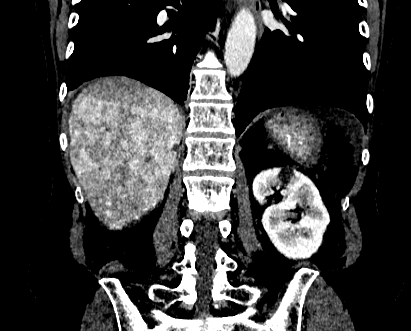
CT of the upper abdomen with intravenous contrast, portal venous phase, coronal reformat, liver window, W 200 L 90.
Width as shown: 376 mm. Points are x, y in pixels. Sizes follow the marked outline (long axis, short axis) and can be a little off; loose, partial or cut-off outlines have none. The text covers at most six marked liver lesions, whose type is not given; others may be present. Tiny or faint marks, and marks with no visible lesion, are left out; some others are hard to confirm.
- Findings: This plane shows at least six marked areas, which belong to at least two liver lesions. (1a) Large lobulated slightly hypoattenuating part, in the right liver lobe, at (125, 197). (1b) Faintly hyperattenuating part in the right lobe, at (95, 115). (1c) Hypoattenuating part, mainly in the right lobe, at (155, 130). (1d) Hypoattenuating part in the right hepatic lobe, at (125, 119). (1e) Ovoid hypoattenuating part, 18 by 14 mm, in the right hepatic lobe, at (99, 152). (2) Hypoattenuating lesion, 7 mm, in the right liver lobe, at (76, 156). Lesion 2 is too small to characterize.
- Appearance: Part 1a's attenuation is about 100 HU; the adjacent liver is about 115 HU. It shows heterogeneous contrast enhancement, from about 70 to 135 HU. Its outline is notched, as when neighboring lesions touch.
- Impression: Multiple liver lesions in the right lobe.